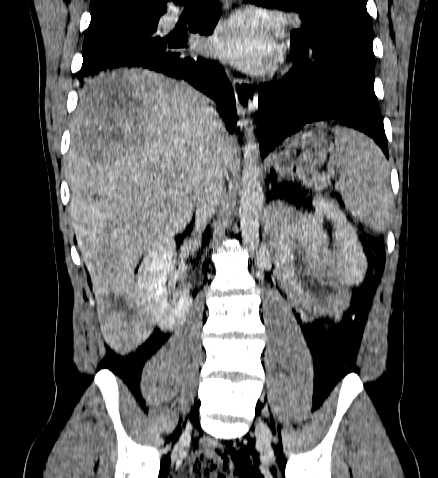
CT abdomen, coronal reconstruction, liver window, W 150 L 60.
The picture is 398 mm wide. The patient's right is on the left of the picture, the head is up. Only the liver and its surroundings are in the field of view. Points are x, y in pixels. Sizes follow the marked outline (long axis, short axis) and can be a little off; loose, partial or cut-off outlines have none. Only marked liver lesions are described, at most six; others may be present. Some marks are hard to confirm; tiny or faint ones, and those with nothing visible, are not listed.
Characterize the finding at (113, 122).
Large mildly hypoattenuating lesion in the right liver lobe. It is hypoattenuating to the liver parenchyma by about 15 HU (60 versus 75 HU).
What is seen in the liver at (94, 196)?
Hypoattenuating lesion in the right lobe.
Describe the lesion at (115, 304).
Lobulated hypoattenuating lesion in the right liver lobe. Only its margin lies in this plane. It measures about 45 HU against about 75 HU in the liver around it. Its outline is notched, as when neighboring lesions touch.